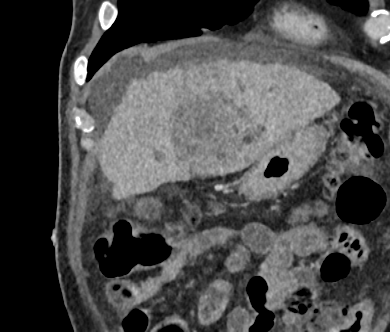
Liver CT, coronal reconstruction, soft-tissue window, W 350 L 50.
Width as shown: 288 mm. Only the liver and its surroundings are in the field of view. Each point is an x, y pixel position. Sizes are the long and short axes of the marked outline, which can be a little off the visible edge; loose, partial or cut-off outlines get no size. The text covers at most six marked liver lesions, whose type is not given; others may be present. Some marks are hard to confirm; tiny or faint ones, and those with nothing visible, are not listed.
Two marked liver lesions are seen on this plane. (1) Large hypoattenuating lesion in the left liver lobe, at (205, 127). (2) 10 by 9 mm round hypoattenuating focal lesion in the left liver lobe, at (159, 156). Lesion 1's attenuation is about 55 HU; the adjacent liver is about 80 HU.